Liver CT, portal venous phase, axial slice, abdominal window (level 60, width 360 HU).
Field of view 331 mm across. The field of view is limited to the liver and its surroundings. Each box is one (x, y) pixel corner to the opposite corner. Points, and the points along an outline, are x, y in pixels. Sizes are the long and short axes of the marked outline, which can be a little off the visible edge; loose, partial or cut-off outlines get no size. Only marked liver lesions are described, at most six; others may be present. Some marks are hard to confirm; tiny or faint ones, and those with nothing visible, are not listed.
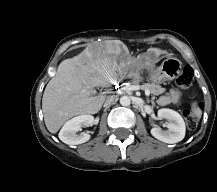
- Findings: A large hypoattenuating lesion is seen mostly in the left hepatic lobe.
- Appearance: Its attenuation is about 80 HU; the adjacent liver is about 100 HU. It could be a cluster of lesions or two adjacent lesions that have merged.
- Position: (114, 52).
- Impression: Large hypoattenuating lesion mostly in the left hepatic lobe on this slice.